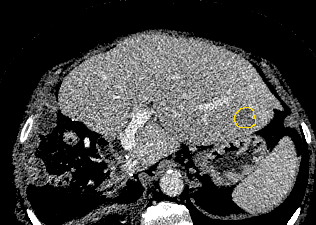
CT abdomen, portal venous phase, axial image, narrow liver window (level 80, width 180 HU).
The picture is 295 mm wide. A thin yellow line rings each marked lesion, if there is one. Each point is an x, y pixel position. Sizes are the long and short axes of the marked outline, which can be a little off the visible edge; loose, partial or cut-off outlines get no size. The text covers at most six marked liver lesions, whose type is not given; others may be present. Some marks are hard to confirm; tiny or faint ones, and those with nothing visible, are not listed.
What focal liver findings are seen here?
This slice shows a round hypoattenuating focal lesion in the liver, about 19 x 18 mm.
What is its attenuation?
It is hypoattenuating to the liver parenchyma by about 20 HU (70 versus 90 HU).